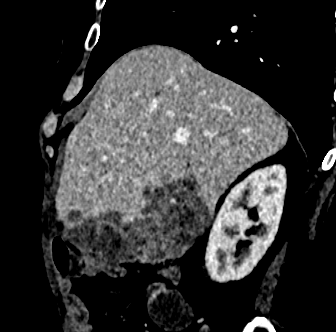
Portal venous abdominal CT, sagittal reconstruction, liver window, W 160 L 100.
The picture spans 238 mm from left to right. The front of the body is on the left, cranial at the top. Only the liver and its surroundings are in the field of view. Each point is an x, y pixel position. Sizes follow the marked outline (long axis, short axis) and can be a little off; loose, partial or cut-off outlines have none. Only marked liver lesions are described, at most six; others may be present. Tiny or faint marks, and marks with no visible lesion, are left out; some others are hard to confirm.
FINDINGS: A hypoattenuating lesion is seen mainly in the right lobe, subcapsular; it measures about 10.2 x 5.6 cm overall on this plane. Its attenuation is about 60 HU; the adjacent liver is about 110 HU. It may consist of adjoining lesions.
Conclusion: Hypoattenuating lesion mainly in the right lobe, up to 10.2 cm here.